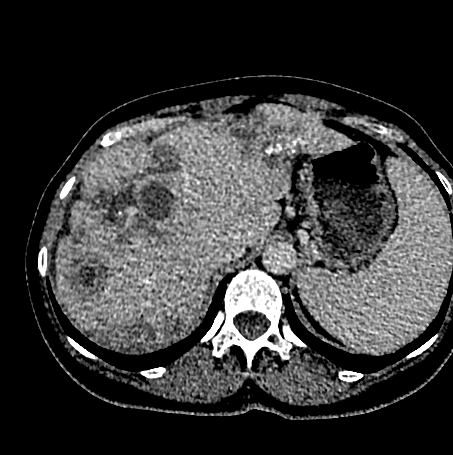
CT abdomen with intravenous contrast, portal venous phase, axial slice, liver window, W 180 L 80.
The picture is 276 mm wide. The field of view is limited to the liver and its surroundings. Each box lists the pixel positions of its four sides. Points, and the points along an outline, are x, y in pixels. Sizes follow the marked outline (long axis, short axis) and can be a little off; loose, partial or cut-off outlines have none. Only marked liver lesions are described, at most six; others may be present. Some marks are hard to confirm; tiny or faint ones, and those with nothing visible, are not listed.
On this image: This slice shows five marked areas, which belong to four liver lesions. (1a) Lobulated hypoattenuating part mostly in the right hepatic lobe, 64 x 48 mm overall, within left=84, top=144, right=179, bottom=243. (2) Hypoattenuating mass, in the left liver lobe, at (248, 131). (1b) 30 x 26 mm round hypoattenuating part in the right liver lobe, within left=64, top=254, right=109, bottom=301. (3) Hypoattenuating focal lesion in the right hepatic lobe, subcapsular, at (173, 328). (4) Hypoattenuating lesion, in the right liver lobe, at (141, 326). Part 1a is hypoattenuating to the liver parenchyma by about 35 HU (55 versus 90 HU). It is partially enhancing, ranging from about 25 to 95 HU. Its outline is notched, as when neighboring lesions touch.
Impression: Multiple liver lesions in both lobes. All are hypoattenuating to the liver.